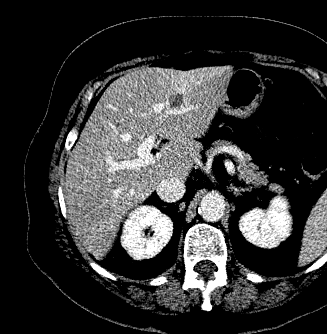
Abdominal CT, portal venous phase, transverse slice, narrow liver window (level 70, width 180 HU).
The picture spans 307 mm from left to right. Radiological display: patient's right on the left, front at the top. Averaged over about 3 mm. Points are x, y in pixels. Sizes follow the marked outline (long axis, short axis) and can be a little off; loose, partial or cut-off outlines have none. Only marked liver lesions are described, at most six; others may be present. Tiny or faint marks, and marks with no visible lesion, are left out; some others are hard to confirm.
{"findings": "Round poorly enhancing, hypoattenuating lesion in the left hepatic lobe, about 1.5 x 1.3 cm.", "appearance": "It measures about 40 HU against about 95 HU in the liver around it.", "impression": "Round poorly enhancing, hypoattenuating lesion, 1.5 cm, in the left hepatic lobe."}